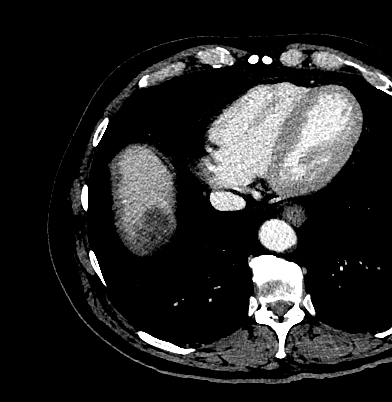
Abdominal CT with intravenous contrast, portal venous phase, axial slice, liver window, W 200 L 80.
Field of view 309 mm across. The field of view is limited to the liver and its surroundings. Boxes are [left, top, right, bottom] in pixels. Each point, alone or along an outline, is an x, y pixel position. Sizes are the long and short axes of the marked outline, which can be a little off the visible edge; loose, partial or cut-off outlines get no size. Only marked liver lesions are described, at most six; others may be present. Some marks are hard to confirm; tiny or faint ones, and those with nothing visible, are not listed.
{"findings": "A hypoattenuating, poorly enhancing mass is seen in the right lobe; it measures about 40 by 31 mm on this slice.", "appearance": "It is hypoattenuating to the liver parenchyma by about 65 HU (35 versus 100 HU).", "position": "[132, 206, 174, 254].", "impression": "Hypoattenuating, poorly enhancing mass in the right lobe, up to 4.0 cm here."}